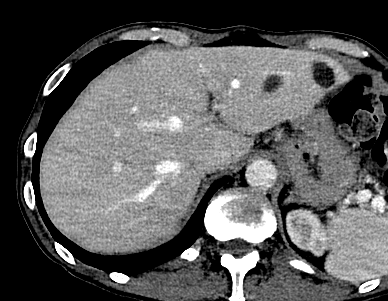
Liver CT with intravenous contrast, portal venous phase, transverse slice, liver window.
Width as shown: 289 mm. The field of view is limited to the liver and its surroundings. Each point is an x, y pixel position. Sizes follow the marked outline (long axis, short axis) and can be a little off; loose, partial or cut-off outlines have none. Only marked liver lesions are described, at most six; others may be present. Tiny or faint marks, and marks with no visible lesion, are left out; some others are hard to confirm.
Findings: Two marked liver lesions are seen on this slice. (1) Oval hypoattenuating lesion, 22 x 16 mm, in the left hepatic lobe, at (323, 75). (2) Oval hypoattenuating lesion in the left liver lobe, at (272, 83). It is larger on the slices above. Lesion 1 is hypoattenuating to the liver parenchyma by about 105 HU (10 versus 115 HU). It is well defined.
Conclusion: Multiple liver lesions in the left lobe, up to 2.2 cm here.